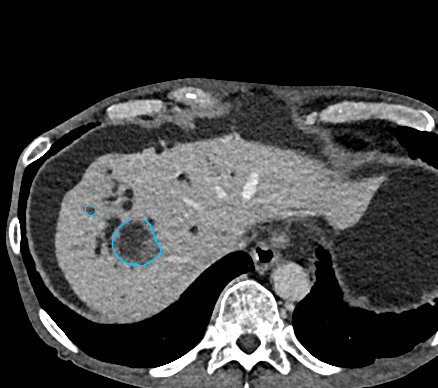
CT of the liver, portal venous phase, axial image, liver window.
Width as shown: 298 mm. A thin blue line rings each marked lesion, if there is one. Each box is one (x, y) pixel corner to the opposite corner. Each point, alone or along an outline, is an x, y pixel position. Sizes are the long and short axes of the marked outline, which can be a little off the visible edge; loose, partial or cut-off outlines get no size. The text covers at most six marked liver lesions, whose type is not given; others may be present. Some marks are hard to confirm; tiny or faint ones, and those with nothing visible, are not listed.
Description: This slice shows two marked areas that join into one lesion outside it. (1a) 3.3 x 3.1 cm poorly enhancing, hypoattenuating part in the right hepatic lobe, at (134, 243). (1b) 0.7 cm hypoattenuating part in the right hepatic lobe, at (90, 210). Part 1a is hypoattenuating to the liver parenchyma by about 55 HU (40 versus 95 HU).